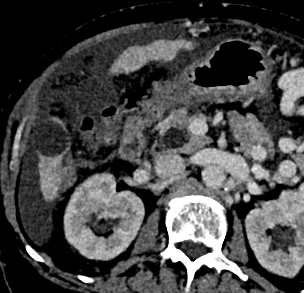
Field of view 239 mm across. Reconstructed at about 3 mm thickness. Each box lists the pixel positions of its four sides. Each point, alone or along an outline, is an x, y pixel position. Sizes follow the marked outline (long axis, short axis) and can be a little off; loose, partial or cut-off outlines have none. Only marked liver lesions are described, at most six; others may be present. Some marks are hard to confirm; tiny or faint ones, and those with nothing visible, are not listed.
Liver CT with intravenous contrast, portal venous phase, axial image, liver window.
FINDINGS: Two marked liver lesions are seen on this slice. (1) Round focal lesion, 2.8 x 2.6 cm, in the right hepatic lobe, within left=35, top=121, right=66, bottom=155. (2) Hypoattenuating lesion, in the left hepatic lobe, at (183, 53).
Impression: Multiple liver lesions in both lobes, up to 2.8 cm here.